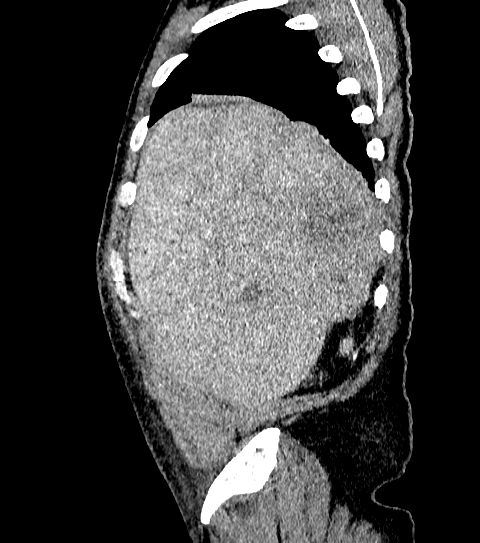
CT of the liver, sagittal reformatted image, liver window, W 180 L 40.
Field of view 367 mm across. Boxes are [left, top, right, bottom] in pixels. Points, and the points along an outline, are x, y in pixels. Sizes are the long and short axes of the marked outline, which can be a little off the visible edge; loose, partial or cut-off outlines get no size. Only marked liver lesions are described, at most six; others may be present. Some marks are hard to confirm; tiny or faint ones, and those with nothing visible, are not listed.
{"findings": "This plane shows at least three marked liver lesions. (1) Large slightly hypoattenuating lesion in the right liver lobe, at (332, 217). (2) Ovoid hypoattenuating lesion, 20 x 14 mm, in the right lobe, within [238, 282, 260, 302]. (3) 8 mm hypoattenuating focal lesion in the right hepatic lobe, posteriorly, within [336, 274, 345, 282].", "appearance": "Lesion 1 is hypoattenuating to the liver parenchyma by about 15 HU (45 versus 60 HU).", "impression": "Multiple liver lesions in the right lobe. All are hypoattenuating to the liver."}